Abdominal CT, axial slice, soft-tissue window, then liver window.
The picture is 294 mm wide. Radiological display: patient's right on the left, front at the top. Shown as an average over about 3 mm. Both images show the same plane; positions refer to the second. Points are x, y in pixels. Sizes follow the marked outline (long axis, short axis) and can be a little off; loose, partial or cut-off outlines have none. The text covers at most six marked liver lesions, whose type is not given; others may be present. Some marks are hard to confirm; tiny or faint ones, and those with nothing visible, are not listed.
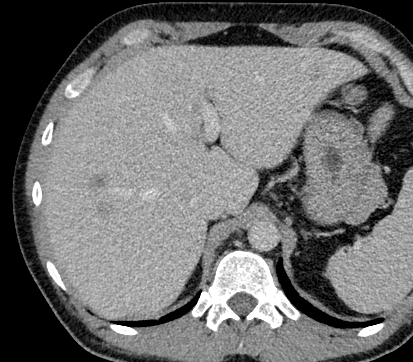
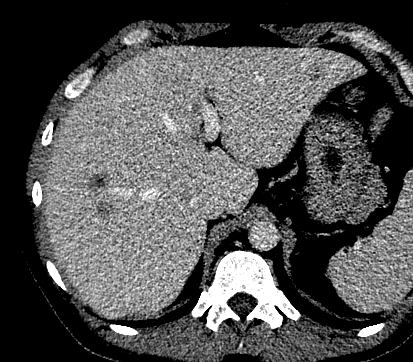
Description: This slice shows three marked liver lesions. (1) Hypoattenuating lesion, 15 x 12 mm, in the right lobe, at (96, 182). (2) 12 x 12 mm round hypoattenuating focal lesion in the right hepatic lobe, at (104, 209). (3) Hypoattenuating lesion, in the left hepatic lobe, at (317, 75). Lesion 1's attenuation is about 60 HU; the adjacent liver is about 100 HU.
Conclusion: Multiple liver lesions in both lobes. All are hypoattenuating to the liver.